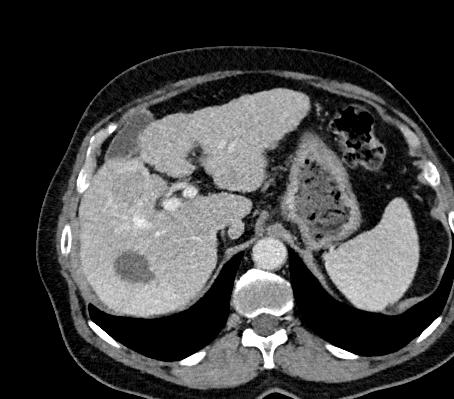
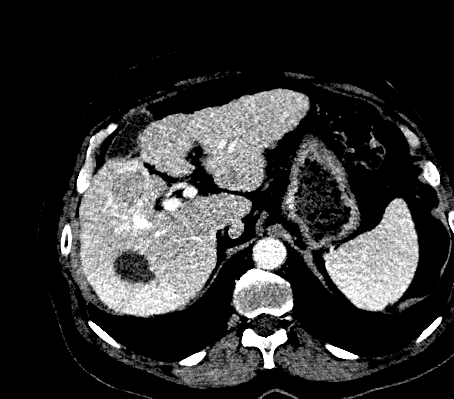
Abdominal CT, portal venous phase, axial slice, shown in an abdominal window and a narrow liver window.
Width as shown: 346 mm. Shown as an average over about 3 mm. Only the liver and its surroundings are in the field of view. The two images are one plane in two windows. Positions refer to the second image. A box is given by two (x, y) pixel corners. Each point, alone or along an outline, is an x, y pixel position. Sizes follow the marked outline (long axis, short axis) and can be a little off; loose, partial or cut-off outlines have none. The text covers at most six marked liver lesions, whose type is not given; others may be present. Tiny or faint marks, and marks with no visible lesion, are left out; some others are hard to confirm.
This slice shows at least two marked liver lesions. (1) Ovoid hypoattenuating lesion, 33 by 24 mm, in the right liver lobe, posteriorly, outline (127, 251) (137, 252) (146, 258) (149, 264) (149, 268) (154, 274) (153, 279) (147, 283) (130, 282) (122, 279) (116, 273) (114, 267) (115, 259) (119, 255). (2) 28 by 24 mm round hypoattenuating lesion in the right hepatic lobe, outline (131, 172) (140, 172) (144, 177) (144, 184) (142, 195) (129, 205) (115, 199) (111, 188) (115, 178) (119, 175). Lesion 1 is hypoattenuating to the liver parenchyma by about 85 HU (30 versus 115 HU). Its margin is well defined.